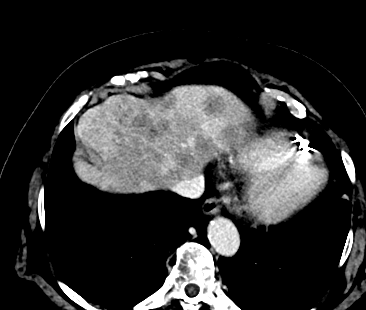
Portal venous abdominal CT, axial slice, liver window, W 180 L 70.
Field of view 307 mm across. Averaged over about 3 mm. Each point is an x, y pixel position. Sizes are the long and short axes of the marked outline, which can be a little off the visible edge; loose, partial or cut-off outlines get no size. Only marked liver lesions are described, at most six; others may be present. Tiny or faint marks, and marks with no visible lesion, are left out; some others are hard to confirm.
FINDINGS: This slice shows five marked areas, which belong to two liver lesions. (1a) Mildly hypoattenuating part, mainly in the left lobe, at (151, 125). It is larger on the slices below. (2) Hypoattenuating mass lesion in the left lobe, 3.8 x 1.8 cm overall, at (204, 146). (1b) Round hypoattenuating part, in the left lobe, at (215, 105). This slice passes near its upper end. (1c) Ovoid hypoattenuating part in the left hepatic lobe, at (230, 133). This slice passes near its upper end. (1d) Hypoattenuating part, in the left liver lobe, at (247, 124). This slice passes near its upper end. Part 1a's attenuation is about 80 HU; the adjacent liver is about 95 HU. It could be a cluster of lesions or two adjacent lesions that have merged.
Summary: Multiple liver lesions in the left lobe. All are hypoattenuating to the liver.